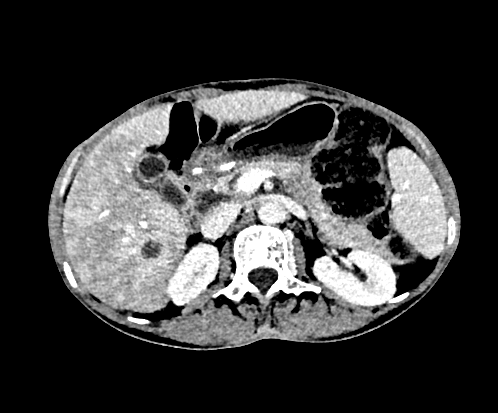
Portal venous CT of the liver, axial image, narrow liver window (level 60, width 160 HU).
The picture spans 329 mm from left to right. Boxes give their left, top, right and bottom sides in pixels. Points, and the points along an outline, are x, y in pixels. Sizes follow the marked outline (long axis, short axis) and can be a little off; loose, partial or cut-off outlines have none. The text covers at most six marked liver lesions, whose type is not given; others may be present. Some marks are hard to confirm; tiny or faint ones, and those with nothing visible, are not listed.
On this image: This slice shows a hypoattenuating focal lesion in the right hepatic lobe, about 1.3 x 1.2 cm. It is hypoattenuating to the liver parenchyma by about 70 HU (30 versus 100 HU). It is well defined. It lies within left=142, top=241, right=160, bottom=257.
Impression: Hypoattenuating focal lesion in the right hepatic lobe, up to 1.3 cm here.